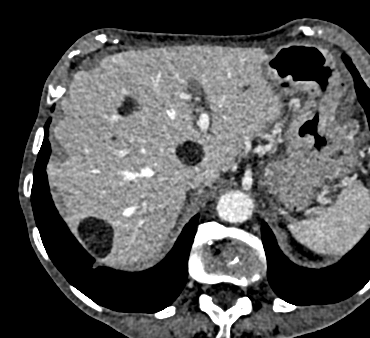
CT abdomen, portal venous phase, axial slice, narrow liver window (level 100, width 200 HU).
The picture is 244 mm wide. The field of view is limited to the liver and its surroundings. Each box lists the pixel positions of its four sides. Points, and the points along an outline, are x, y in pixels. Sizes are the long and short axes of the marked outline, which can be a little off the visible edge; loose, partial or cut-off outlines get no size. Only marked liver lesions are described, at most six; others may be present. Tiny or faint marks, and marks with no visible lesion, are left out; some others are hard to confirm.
- Findings: Five marked liver lesions are seen on this slice. (1) Hypoattenuating lesion, 28 by 20 mm, in the right hepatic lobe, posteriorly, subcapsular, outline (86, 218) (103, 220) (111, 227) (112, 241) (110, 249) (106, 254) (98, 255) (91, 251) (80, 236) (78, 226). (2) Rounded hypoattenuating focal lesion, 18 by 16 mm, in the liver, outline (187, 141) (198, 144) (203, 152) (201, 159) (194, 165) (185, 164) (177, 155) (177, 148). (3) Hypoattenuating lesion, 13 by 11 mm, in the liver, outline (127, 97) (135, 101) (137, 104) (137, 109) (124, 115) (118, 110) (124, 99). (4) 5 mm hypoattenuating lesion in the left hepatic lobe, within left=243, top=85, right=249, bottom=90. (5) Hypoattenuating lesion, 4 mm, in the right liver lobe, within left=111, top=136, right=116, bottom=140. Lesions 4 and 5 are too small to characterize.
- Appearance: Lesion 1 is hypoattenuating to the liver parenchyma by about 95 HU (25 versus 120 HU). Its margin is well defined.
- Impression: Five liver lesions in both lobes, the largest 2.8 cm on this slice. All are hypoattenuating to the liver.